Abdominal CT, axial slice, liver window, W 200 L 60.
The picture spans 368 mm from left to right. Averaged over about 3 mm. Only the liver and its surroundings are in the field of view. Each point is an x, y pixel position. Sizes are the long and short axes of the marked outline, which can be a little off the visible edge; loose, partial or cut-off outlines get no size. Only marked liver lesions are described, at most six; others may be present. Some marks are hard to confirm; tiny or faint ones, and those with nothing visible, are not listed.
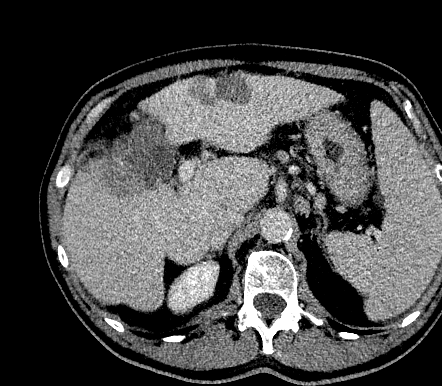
Findings: This slice shows two marked areas that join into one lesion outside it. (1a) Large hypoattenuating part in the right lobe, at (147, 157). (1b) 5.2 x 2.5 cm hypoattenuating part mostly in the left hepatic lobe, subcapsular, at (233, 87). Part 1a measures about 40 HU against about 80 HU in the liver around it.